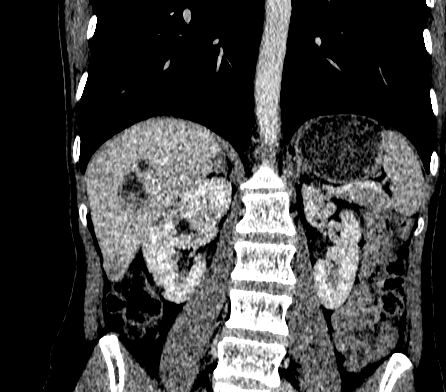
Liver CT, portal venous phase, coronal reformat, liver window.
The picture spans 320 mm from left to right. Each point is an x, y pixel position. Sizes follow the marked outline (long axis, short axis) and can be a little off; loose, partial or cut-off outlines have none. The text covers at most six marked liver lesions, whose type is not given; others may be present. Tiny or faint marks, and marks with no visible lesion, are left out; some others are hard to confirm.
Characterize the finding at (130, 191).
Lobulated hypoattenuating lesion in the right lobe, about 37 by 25 mm overall. Its attenuation is about 45 HU; the adjacent liver is about 100 HU. It enhances only in part, measuring from about 15 to 80 HU. It may consist of adjoining lesions.
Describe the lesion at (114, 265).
Hypoattenuating focal lesion in the right lobe. Its attenuation is about 75 HU; the adjacent liver is about 95 HU.